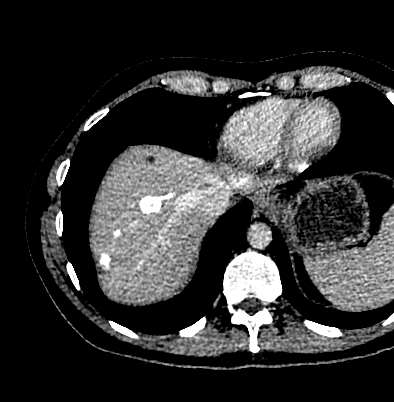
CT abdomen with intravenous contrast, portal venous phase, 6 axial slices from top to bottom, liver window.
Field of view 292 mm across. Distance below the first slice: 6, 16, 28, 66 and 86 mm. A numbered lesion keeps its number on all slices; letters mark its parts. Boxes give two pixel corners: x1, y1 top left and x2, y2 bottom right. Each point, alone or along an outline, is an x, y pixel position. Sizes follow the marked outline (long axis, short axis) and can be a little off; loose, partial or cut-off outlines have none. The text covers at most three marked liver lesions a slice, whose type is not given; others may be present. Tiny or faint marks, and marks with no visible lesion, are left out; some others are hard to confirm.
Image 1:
This slice shows three marked liver lesions. (1) 16 x 14 mm rounded markedly hyperattenuating lesion in the right liver lobe, within x1=140 y1=195 x2=160 y2=212. (2) Markedly hyperattenuating lesion, 9 mm, in the right lobe, posteriorly, within x1=99 y1=255 x2=109 y2=266. (3) Hypoattenuating lesion, 6 mm, in the right hepatic lobe, within x1=146 y1=156 x2=154 y2=162. At this size, lesion 3 is too small to characterize. A markedly hyperattenuating focus of over 500 HU lies within lesion 1 at (144, 203).
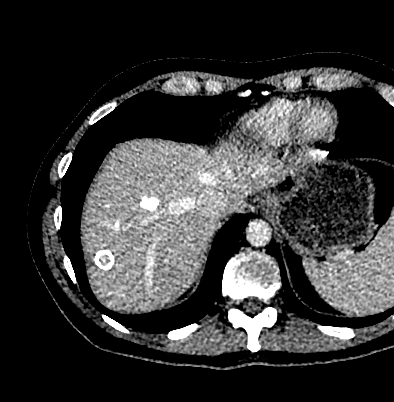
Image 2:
This slice shows two marked liver lesions. (2) 14 x 14 mm round hyperattenuating focal lesion in the right hepatic lobe, toward the back, within x1=94 y1=251 x2=112 y2=269. (1) 13 x 12 mm round markedly hyperattenuating focal lesion in the right lobe, within x1=142 y1=196 x2=158 y2=211. Lesion 2 measures about 160 HU against about 100 HU in the liver around it. A markedly hyperattenuating focus of over 300 HU lies within it at (104, 252).
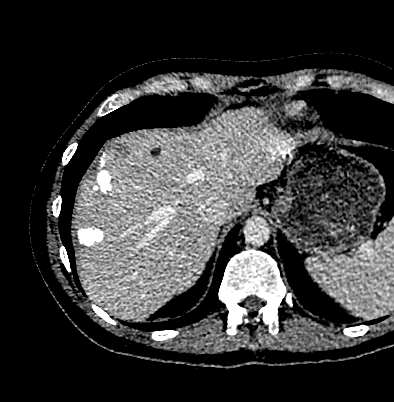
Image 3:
This slice shows four marked liver lesions. (4) Ovoid markedly hyperattenuating lesion, 19 x 14 mm, in the right lobe, within x1=77 y1=226 x2=101 y2=245. (5) Markedly hyperattenuating focal lesion, 16 x 10 mm, in the right hepatic lobe, within x1=97 y1=172 x2=110 y2=192. (6) Hypoattenuating lesion in the right lobe, toward the front, at (123, 149). Lesion 4 contains markedly hyperattenuating material (over 300 HU) at (88, 235).
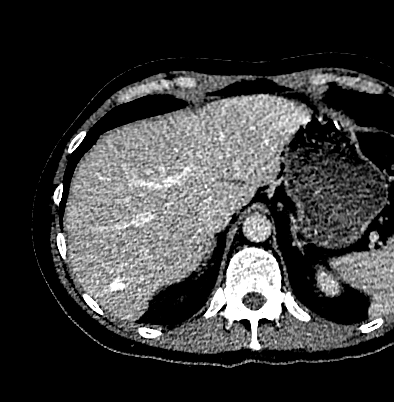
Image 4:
(7) A markedly hyperattenuating lesion is seen in the right lobe, posteriorly; it measures about 9 mm on this slice. Location on the image: x1=112 y1=279 x2=123 y2=289.
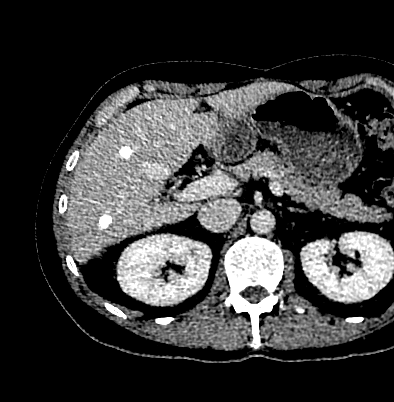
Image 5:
This slice shows two marked liver lesions. (8) Round markedly hyperattenuating focal lesion, 10 x 10 mm, in the right lobe, within x1=98 y1=215 x2=111 y2=227. (9) 9 mm markedly hyperattenuating lesion in the right lobe, toward the front, within x1=120 y1=146 x2=130 y2=157. Lesion 9 is too small to characterize. Lesion 8 contains markedly hyperattenuating material (over 300 HU) at (103, 223).
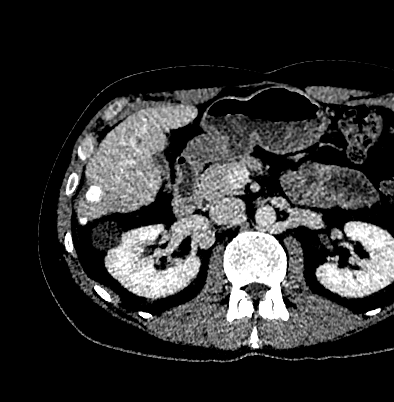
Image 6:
(10) Round markedly hyperattenuating lesion in the right hepatic lobe, about 12 x 11 mm. A markedly hyperattenuating focus of over 300 HU lies within it at (95, 197). It lies within x1=86 y1=186 x2=100 y2=200.
IMPRESSION: 11 marked liver lesions are seen on these slices. The largest by volume is 1.6 x 1.3 x 1.8 cm in extent (transverse x anteroposterior x craniocaudal), about 2.2 mL.